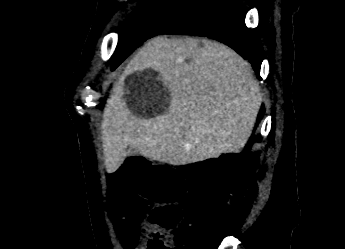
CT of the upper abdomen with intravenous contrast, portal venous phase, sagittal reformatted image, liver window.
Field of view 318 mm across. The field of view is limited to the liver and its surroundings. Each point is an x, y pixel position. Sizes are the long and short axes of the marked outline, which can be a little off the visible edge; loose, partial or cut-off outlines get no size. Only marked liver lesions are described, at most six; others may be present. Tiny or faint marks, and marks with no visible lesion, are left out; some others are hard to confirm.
{"findings": "Three marked liver lesions are seen on this plane. (1) 49 by 44 mm round hypoattenuating, poorly enhancing mass in the right liver lobe, at (145, 94). (2) Hypoattenuating lesion, 6 mm, in the right liver lobe, at (187, 60). (3) Hypoattenuating lesion, 6 by 4 mm, in the right lobe, at (199, 44). At this size, lesion 3 is too small to characterize.", "appearance": "Lesion 1 is hypoattenuating to the liver parenchyma by about 65 HU (45 versus 110 HU). Its margin is well defined.", "impression": "Three liver lesions in the right lobe, the largest 4.9 cm on this plane. All are hypoattenuating to the liver."}